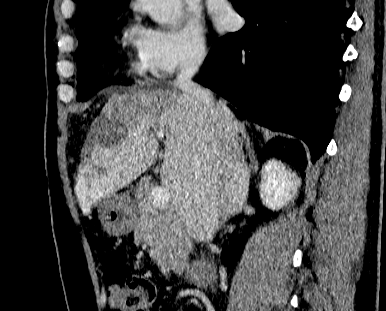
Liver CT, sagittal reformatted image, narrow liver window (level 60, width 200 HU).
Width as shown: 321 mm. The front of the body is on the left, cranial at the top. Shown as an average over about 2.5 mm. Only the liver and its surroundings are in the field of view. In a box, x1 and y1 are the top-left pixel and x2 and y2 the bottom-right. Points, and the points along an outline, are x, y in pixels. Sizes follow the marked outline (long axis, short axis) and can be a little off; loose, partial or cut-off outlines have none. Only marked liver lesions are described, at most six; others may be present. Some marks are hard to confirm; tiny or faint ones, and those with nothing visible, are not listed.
- Findings: This plane shows a large hypoattenuating mass lesion mainly in the left lobe, subcapsular.
- Appearance: Its attenuation is about 50 HU; the adjacent liver is about 85 HU. It could be a cluster of lesions or two adjacent lesions that have merged.
- Position: (110, 130).
- Impression: Large hypoattenuating mass lesion mainly in the left lobe on this plane.